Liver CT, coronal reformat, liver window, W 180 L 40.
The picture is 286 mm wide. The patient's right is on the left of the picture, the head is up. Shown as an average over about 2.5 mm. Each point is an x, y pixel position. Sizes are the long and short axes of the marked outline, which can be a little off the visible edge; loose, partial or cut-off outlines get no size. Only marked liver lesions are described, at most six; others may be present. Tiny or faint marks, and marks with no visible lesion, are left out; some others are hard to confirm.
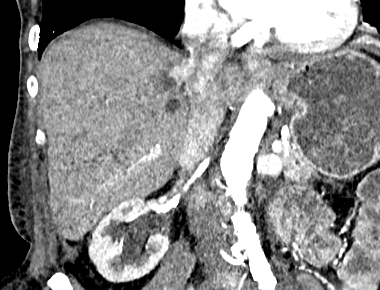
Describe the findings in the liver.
Rounded hypoattenuating lesion in the liver, about 12 x 11 mm.
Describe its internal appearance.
It measures about 10 HU against about 60 HU in the liver around it.
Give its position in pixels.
Position: (172, 105).